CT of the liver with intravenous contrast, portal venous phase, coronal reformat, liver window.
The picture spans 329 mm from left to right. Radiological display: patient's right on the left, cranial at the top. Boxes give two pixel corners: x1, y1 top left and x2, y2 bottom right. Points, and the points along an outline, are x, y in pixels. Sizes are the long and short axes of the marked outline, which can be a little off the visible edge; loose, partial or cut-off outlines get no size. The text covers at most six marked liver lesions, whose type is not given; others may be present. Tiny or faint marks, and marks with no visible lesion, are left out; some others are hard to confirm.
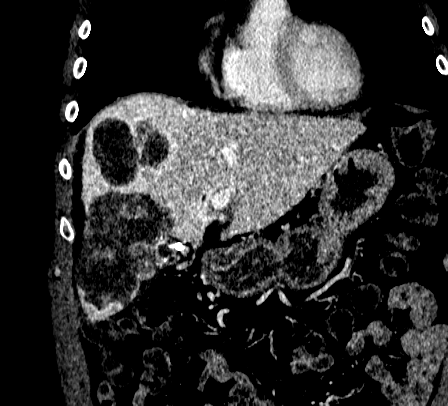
One marked liver lesion appears as at least two separate parts on this plane. (1a) 91 by 61 mm hypoattenuating part mainly in the right lobe, within x1=75 y1=191 x2=172 y2=308. (1b) Lobulated hypoattenuating part, 57 by 45 mm overall, mainly in the right lobe, within x1=92 y1=118 x2=167 y2=186. Part 1a's attenuation is about 45 HU; the adjacent liver is about 120 HU. It is partially enhancing.